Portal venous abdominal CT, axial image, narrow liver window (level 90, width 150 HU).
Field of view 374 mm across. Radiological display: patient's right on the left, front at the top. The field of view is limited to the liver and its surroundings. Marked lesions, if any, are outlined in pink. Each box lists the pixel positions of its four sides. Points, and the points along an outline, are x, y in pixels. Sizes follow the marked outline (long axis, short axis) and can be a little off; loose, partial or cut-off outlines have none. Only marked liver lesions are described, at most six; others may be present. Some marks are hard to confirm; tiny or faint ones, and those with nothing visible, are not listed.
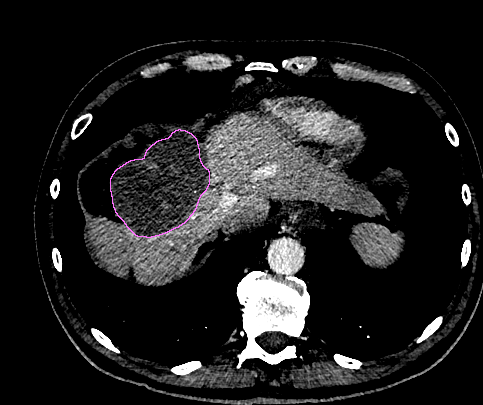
- Findings: This slice shows a poorly enhancing, hypoattenuating lesion mainly in the right lobe, subcapsular, about 88 x 68 mm.
- Appearance: Its attenuation is about 40 HU; the adjacent liver is about 90 HU.
- Impression: Poorly enhancing, hypoattenuating lesion mainly in the right lobe, up to 8.8 cm here.